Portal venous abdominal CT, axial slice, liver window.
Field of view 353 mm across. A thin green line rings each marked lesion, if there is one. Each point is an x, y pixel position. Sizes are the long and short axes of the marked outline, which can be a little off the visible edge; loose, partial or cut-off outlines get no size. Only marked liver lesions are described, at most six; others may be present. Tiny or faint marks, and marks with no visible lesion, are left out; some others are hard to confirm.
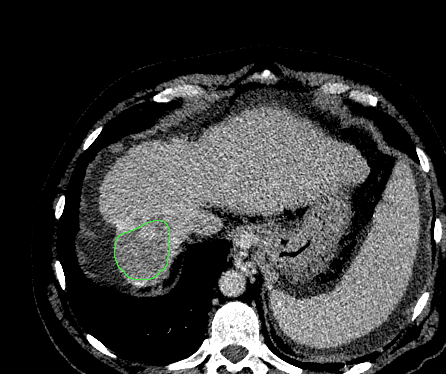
On this image: Hypoattenuating mass mainly in the right lobe, about 51 by 43 mm. It measures about 65 HU against about 85 HU in the liver around it.
Conclusion: Hypoattenuating mass mainly in the right lobe, up to 5.1 cm here.